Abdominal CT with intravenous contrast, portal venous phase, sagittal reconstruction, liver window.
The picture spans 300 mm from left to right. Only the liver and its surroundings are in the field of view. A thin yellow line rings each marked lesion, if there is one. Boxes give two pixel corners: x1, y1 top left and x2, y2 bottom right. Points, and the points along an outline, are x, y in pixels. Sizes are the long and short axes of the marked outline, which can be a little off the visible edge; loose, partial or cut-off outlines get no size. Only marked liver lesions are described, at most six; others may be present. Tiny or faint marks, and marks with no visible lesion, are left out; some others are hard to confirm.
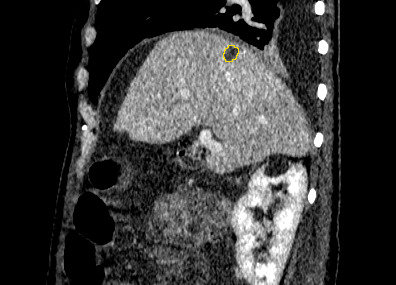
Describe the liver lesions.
Hypoattenuating lesion in the right liver lobe, about 12 by 9 mm.
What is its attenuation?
It is hypoattenuating to the liver parenchyma by about 70 HU (40 versus 110 HU). Its margin is well defined.